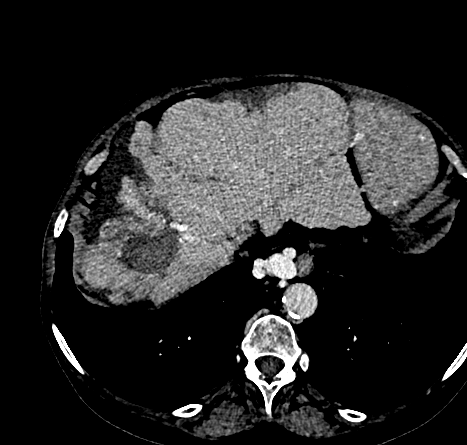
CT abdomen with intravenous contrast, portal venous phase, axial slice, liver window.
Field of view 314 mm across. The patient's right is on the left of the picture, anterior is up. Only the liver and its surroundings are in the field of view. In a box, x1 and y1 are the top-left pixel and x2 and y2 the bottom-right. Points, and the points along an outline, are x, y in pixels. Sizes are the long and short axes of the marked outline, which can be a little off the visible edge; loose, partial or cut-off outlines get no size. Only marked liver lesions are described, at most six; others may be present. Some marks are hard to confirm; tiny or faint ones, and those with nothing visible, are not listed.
{"findings": "There is a hypoattenuating, poorly enhancing mass lesion in the right lobe.", "appearance": "It measures about 50 HU against about 80 HU in the liver around it.", "position": "(146, 252).", "impression": "Hypoattenuating, poorly enhancing mass lesion in the right lobe on this slice."}